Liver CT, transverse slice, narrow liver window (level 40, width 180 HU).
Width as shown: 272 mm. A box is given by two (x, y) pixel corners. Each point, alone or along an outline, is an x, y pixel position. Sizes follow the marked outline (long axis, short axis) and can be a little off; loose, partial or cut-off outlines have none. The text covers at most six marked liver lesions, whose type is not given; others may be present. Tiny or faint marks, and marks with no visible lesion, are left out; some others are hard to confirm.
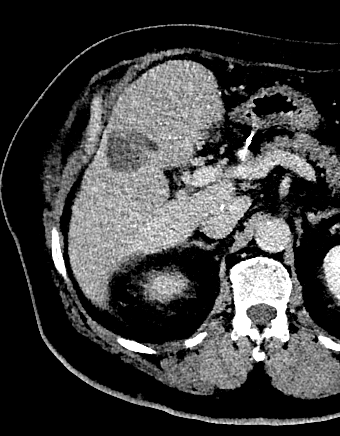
On this image: This slice shows a rounded hypoattenuating mass in the right hepatic lobe. It is larger on the slices above. Its attenuation is about 25 HU; the adjacent liver is about 65 HU. Location on the image: (126, 150).
Impression: Rounded hypoattenuating mass in the right hepatic lobe.